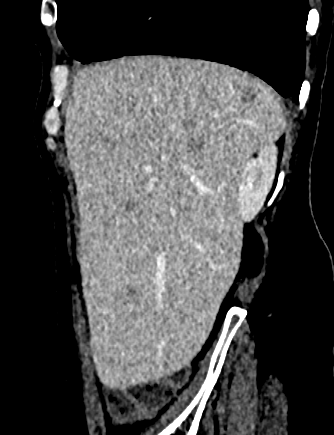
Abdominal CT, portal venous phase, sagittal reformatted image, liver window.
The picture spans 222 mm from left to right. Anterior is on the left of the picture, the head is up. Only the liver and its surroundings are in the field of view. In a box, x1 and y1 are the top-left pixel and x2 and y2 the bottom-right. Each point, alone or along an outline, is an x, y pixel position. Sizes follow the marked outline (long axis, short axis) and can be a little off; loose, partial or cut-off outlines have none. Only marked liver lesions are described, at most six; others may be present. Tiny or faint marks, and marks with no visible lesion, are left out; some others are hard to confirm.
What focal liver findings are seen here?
This plane shows at least four marked liver lesions. (1) 1.2 x 1.1 cm round hypoattenuating lesion in the right lobe, toward the back, within x1=241 y1=86 x2=256 y2=101. (2) 1.0 x 0.7 cm oval hypoattenuating lesion in the right lobe, within x1=188 y1=139 x2=202 y2=148. (3) 0.8 cm hypoattenuating focal lesion in the right lobe, within x1=123 y1=199 x2=133 y2=210. (4) Hypoattenuating lesion, 0.8 cm, in the right liver lobe, within x1=128 y1=286 x2=138 y2=296. Lesions 3 and 4 are too small to characterize.
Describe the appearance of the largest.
Lesion 1 is hypoattenuating to the liver parenchyma by about 25 HU (75 versus 100 HU).